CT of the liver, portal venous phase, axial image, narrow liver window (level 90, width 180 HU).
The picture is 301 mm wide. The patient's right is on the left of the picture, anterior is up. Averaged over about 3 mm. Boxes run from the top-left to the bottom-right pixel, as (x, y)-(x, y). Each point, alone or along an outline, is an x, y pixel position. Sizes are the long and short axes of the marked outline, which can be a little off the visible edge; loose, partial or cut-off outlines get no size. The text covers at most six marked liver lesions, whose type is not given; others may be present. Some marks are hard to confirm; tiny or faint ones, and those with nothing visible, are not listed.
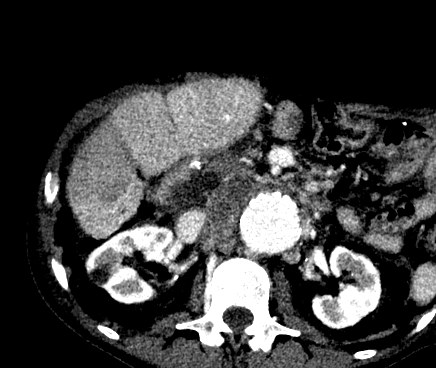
FINDINGS: A hypoattenuating mass is seen in the right lobe; it measures about 53 x 42 mm on this slice. It is hypoattenuating to the liver parenchyma by about 20 HU (90 versus 110 HU). Its bounding box is (71, 127)-(132, 203).
Impression: Hypoattenuating mass, 5.3 cm, in the right lobe.